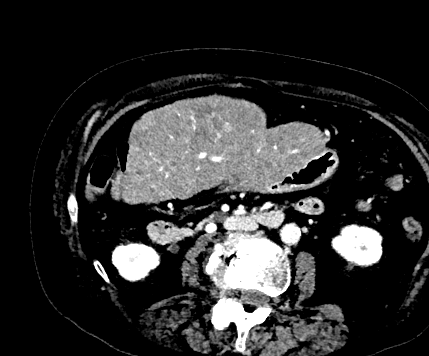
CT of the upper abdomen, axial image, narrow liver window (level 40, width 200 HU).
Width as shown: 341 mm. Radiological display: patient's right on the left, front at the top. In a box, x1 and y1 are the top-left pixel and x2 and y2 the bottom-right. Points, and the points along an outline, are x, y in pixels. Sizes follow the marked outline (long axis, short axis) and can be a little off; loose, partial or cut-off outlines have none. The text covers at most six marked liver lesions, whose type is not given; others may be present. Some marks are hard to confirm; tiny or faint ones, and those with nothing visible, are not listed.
On this image: This slice shows a hypoattenuating lesion in the liver. It is hypoattenuating to the liver parenchyma by about 20 HU (40 versus 60 HU). Location on the image: (203, 111).
IMPRESSION: Hypoattenuating lesion in the liver.